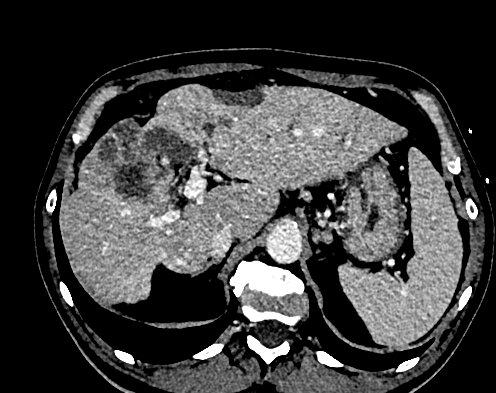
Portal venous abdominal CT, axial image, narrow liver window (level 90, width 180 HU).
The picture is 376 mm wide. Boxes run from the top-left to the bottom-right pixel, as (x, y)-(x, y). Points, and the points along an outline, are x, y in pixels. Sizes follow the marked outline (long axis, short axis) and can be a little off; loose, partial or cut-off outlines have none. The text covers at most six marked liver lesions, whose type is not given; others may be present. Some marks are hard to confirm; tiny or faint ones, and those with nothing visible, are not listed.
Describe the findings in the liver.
This slice shows four marked areas that join into one lesion outside it. (1a) Lobulated hypoattenuating part, 74 by 62 mm overall, mainly in the right lobe, subcapsular, outline (126, 120) (133, 122) (144, 131) (156, 127) (164, 128) (175, 134) (191, 150) (189, 156) (182, 160) (171, 157) (158, 159) (167, 172) (154, 183) (150, 194) (145, 199) (135, 197) (125, 199) (113, 188) (100, 184) (101, 173) (105, 166) (98, 157) (97, 143) (115, 124). (1b) Hypoattenuating, poorly enhancing part, 37 by 15 mm overall, in the left liver lobe, abutting the liver capsule, outline (256, 87) (259, 88) (263, 93) (263, 98) (260, 103) (254, 106) (241, 105) (238, 103) (229, 104) (219, 100) (215, 94) (215, 92) (223, 94) (226, 93) (230, 95) (244, 95) (251, 88). (1c) Poorly enhancing, hypoattenuating part, 11 by 9 mm, in the liver, outline (207, 122) (214, 125) (214, 130) (210, 136) (208, 136) (203, 130) (203, 125). (1d) Hypoattenuating part, in the left liver lobe, at (227, 122).
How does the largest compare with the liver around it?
Part 1a's attenuation is about 55 HU; the adjacent liver is about 105 HU. It enhances only in part, measuring from about 30 to 95 HU. Its outline is notched, as when neighboring lesions touch.